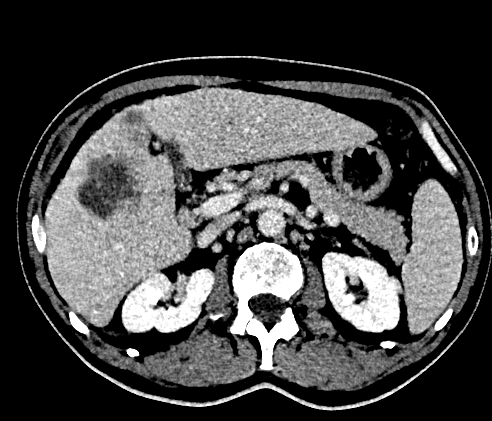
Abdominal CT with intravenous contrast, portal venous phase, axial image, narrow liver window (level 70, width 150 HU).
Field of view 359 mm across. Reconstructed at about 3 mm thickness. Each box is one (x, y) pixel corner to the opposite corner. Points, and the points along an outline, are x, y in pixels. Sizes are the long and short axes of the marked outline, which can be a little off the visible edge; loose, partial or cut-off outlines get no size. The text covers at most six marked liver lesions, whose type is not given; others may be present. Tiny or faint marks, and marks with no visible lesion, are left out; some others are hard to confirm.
Description: This slice shows at least two marked areas that join into one lesion outside it. (1a) Hypoattenuating, poorly enhancing part, in the right lobe, at (111, 181). This slice passes near its lower end. (1b) Ovoid hypoattenuating, poorly enhancing part in the right lobe, anteriorly, at (133, 118). It is larger on the slices above. Part 1a is hypoattenuating to the liver parenchyma by about 60 HU (35 versus 95 HU).